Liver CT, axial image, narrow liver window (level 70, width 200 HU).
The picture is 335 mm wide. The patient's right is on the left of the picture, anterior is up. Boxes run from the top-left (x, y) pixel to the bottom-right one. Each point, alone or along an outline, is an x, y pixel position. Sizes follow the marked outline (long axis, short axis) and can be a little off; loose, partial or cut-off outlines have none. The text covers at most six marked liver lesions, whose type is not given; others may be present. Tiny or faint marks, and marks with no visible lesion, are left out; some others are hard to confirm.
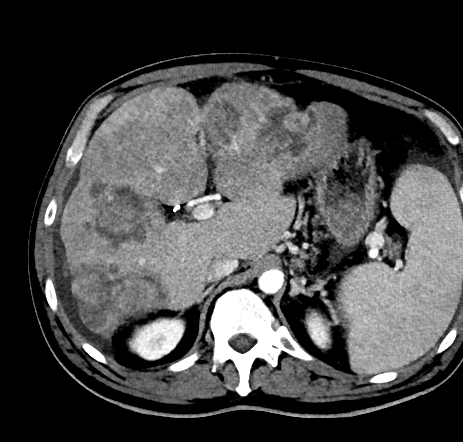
FINDINGS: There are at least five marked areas on this slice; they are parts of at least three liver lesions. (1a) Hypoattenuating part, 72 by 48 mm, in the right hepatic lobe, within (72, 264) to (167, 328). (1b) 56 by 42 mm hypoattenuating part in the right hepatic lobe, within (90, 182) to (147, 248). (1c) Hypoattenuating part, in the left hepatic lobe, at (280, 135). (2) Hypoattenuating lesion, 31 by 25 mm, in the left hepatic lobe, within (204, 101) to (240, 142). (3) Hypoattenuating focal lesion in the left hepatic lobe, at (311, 116). Part 1a is hypoattenuating to the liver parenchyma by about 25 HU (60 versus 85 HU).
IMPRESSION: Multiple liver lesions in both lobes. All are hypoattenuating to the liver.